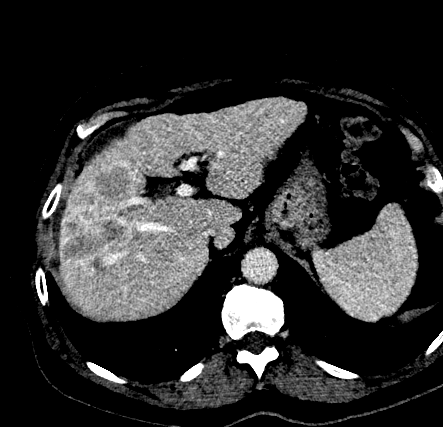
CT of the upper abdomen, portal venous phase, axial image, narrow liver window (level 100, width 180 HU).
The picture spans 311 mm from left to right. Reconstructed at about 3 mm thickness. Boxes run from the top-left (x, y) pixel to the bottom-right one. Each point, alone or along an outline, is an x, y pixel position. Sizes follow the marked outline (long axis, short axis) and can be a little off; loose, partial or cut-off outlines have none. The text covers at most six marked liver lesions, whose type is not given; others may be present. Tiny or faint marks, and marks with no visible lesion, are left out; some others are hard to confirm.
{"findings": "This slice shows four marked areas, which belong to three liver lesions. (1) 25 by 23 mm round hypoattenuating lesion in the right hepatic lobe, outline 115,168 122,168 126,171 129,179 129,185 126,192 121,197 117,199 109,199 100,194 98,191 96,178 101,172 109,171. (2) 16 by 14 mm rounded hypoattenuating lesion in the right lobe, outline 109,220 116,221 122,228 121,235 112,240 104,239 101,233 103,224. (3a) Hypoattenuating part in the right liver lobe, at (72, 249). It is larger on the slices above. (3b) Hypoattenuating part, in the right liver lobe, at (97, 264). It is larger on the slices above.", "appearance": "Lesion 1 is hypoattenuating to the liver parenchyma by about 25 HU (100 versus 125 HU).", "impression": "Multiple liver lesions in the right lobe. All are hypoattenuating to the liver."}